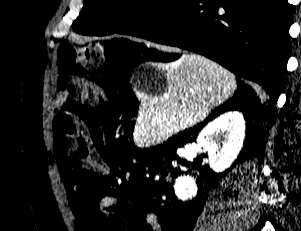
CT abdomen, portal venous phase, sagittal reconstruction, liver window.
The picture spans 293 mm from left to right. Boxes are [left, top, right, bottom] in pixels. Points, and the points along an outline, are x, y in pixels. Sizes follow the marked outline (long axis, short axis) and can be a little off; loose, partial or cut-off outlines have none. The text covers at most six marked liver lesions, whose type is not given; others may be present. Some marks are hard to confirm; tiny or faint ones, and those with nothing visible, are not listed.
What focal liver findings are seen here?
Hypoattenuating lesion in the liver, subcapsular, about 37 x 32 mm.
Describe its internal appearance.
It is hypoattenuating to the liver parenchyma by about 80 HU (30 versus 110 HU).
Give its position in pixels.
It lies within [131, 64, 166, 96].